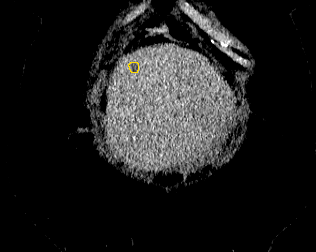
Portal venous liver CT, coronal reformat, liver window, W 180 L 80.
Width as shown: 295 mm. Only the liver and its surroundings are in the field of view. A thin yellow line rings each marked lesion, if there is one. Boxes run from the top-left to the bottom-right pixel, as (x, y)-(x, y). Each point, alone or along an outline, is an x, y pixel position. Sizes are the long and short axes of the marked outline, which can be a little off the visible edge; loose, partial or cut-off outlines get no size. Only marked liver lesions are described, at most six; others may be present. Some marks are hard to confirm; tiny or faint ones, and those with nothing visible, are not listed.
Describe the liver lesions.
Hypoattenuating focal lesion in the liver, about 9 mm.